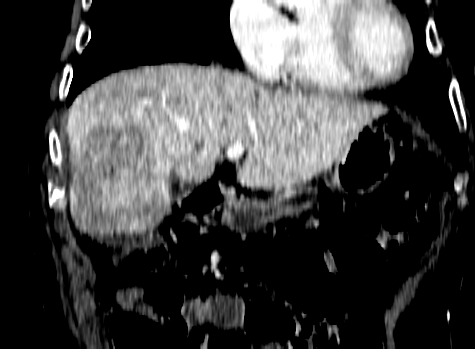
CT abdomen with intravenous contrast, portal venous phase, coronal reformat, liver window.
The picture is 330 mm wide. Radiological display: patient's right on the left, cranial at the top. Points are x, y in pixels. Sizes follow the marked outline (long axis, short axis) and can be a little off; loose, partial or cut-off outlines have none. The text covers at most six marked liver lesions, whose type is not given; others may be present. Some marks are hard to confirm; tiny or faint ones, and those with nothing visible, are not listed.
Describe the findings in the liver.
This plane shows at least two marked liver lesions. (1) 8.6 x 7.1 cm hypoattenuating mass lesion mainly in the right lobe, at (115, 193). (2) Hypoattenuating focal lesion, in the left hepatic lobe, at (256, 94). Only its margin lies in this plane.
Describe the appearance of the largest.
Lesion 1's attenuation is about 85 HU; the adjacent liver is about 110 HU.